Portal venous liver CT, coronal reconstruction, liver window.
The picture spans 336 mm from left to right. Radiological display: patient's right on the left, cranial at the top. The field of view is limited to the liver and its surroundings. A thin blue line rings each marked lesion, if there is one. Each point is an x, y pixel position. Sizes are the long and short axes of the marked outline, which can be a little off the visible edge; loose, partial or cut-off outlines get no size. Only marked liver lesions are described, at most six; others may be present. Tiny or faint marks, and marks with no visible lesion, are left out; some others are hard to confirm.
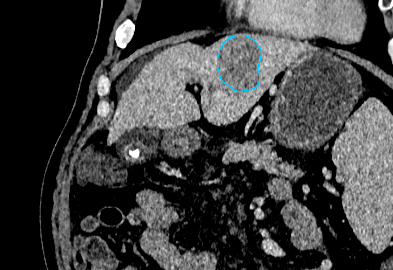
Description: There is an ovoid hypoattenuating lesion in the left lobe, measuring about 47 x 35 mm. It is hypoattenuating to the liver parenchyma by about 30 HU (55 versus 85 HU).
Impression: Ovoid hypoattenuating lesion in the left lobe, 4.7 cm on this plane.